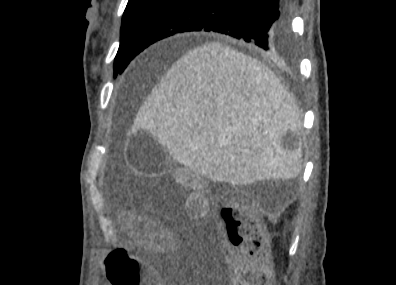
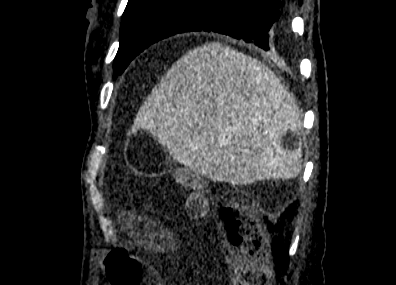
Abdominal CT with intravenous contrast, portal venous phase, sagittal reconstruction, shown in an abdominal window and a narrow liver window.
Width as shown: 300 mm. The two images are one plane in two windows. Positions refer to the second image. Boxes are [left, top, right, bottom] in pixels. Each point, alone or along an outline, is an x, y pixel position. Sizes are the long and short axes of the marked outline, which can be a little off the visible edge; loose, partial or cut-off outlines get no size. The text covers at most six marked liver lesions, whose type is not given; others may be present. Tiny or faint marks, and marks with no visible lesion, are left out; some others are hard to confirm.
On this image: A hypoattenuating, poorly enhancing focal lesion is seen in the right liver lobe, toward the back; it measures about 1.6 x 1.5 cm on this plane. It is hypoattenuating to the liver parenchyma by about 70 HU (45 versus 115 HU). It is well defined. Its bounding box is [281, 131, 298, 149].
Summary: Hypoattenuating, poorly enhancing focal lesion, 1.6 cm, in the right liver lobe.